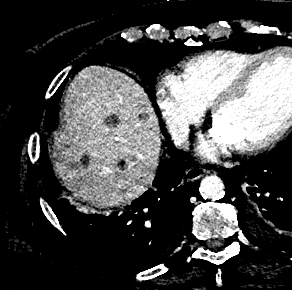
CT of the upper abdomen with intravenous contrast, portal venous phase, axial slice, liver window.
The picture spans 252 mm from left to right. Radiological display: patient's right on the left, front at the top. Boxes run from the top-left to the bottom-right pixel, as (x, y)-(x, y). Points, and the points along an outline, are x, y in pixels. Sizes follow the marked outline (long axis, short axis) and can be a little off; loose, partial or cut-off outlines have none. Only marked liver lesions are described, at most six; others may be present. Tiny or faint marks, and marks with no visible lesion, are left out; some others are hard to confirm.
{"findings": "Five marked liver lesions are seen on this slice. (1) 14 by 11 mm poorly enhancing, hypoattenuating lesion in the right liver lobe, within (104, 114)-(119, 126). (2) 11 by 9 mm hypoattenuating focal lesion in the right hepatic lobe, within (80, 155)-(89, 167). (3) Hypoattenuating focal lesion, 9 mm, in the right hepatic lobe, within (117, 160)-(125, 169). (4) Hypoattenuating focal lesion, 9 by 7 mm, in the liver, within (138, 112)-(148, 119). (5) Hypoattenuating focal lesion, 4 mm, in the right hepatic lobe, within (132, 156)-(135, 160). Lesion 5 is too small to characterize.", "appearance": "Lesion 1 is hypoattenuating to the liver parenchyma by about 65 HU (55 versus 120 HU). It is well circumscribed.", "impression": "Multiple liver lesions, up to 1.4 cm here. All are hypoattenuating to the liver."}